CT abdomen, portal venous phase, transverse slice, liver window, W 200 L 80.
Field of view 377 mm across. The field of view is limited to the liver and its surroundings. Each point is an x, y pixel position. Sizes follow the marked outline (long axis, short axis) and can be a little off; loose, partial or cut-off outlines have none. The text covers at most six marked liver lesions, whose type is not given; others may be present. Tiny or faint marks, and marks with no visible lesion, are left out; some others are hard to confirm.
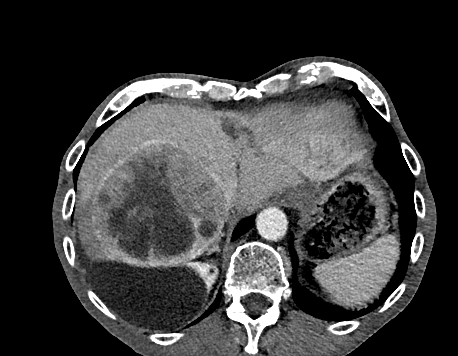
At least two marked liver lesions are seen on this slice. (1) Round hypoattenuating lesion, 11.1 x 9.8 cm, mostly in the right hepatic lobe, at (160, 206). (2) Hypoattenuating mass, in the left liver lobe, at (233, 127). Lesion 1's attenuation is about 55 HU; the adjacent liver is about 90 HU. It is partially enhancing, ranging from about 20 to 90 HU.